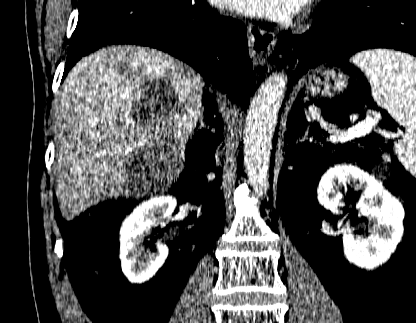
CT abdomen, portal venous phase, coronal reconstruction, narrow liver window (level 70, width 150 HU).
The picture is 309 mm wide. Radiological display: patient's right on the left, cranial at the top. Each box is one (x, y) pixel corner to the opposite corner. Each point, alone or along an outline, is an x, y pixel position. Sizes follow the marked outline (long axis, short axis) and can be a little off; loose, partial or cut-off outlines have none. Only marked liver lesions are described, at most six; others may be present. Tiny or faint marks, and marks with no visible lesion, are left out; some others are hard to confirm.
On this image: Two focal liver lesions are marked on this plane. (1) Lobulated hypoattenuating mass, 91 x 41 mm overall, in the right hepatic lobe, abutting the liver capsule, within (124, 77) to (185, 195). (2) 12 x 11 mm rounded poorly enhancing, hypoattenuating lesion in the right liver lobe, within (118, 59) to (132, 74). Lesion 1 is hypoattenuating to the liver parenchyma by about 45 HU (45 versus 90 HU). It enhances only in part, measuring from about 10 to 80 HU. Its outline is notched, as when neighboring lesions touch.
Impression: Two liver lesions in the right lobe, the largest 9.1 cm on this plane.